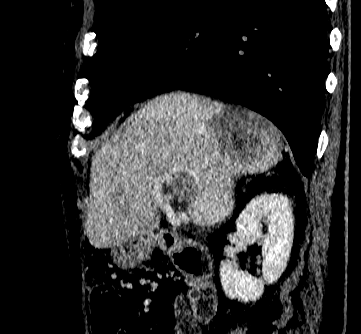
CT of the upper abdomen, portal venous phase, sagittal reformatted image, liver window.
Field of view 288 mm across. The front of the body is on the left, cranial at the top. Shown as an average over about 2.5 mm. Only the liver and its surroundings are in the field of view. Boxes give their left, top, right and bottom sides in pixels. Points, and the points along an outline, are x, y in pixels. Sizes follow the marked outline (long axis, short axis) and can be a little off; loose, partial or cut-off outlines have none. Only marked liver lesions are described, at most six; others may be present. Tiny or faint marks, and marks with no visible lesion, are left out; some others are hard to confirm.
Description: Two marked liver lesions are seen on this plane. (1) 52 x 40 mm hypoattenuating, poorly enhancing mass lesion in the right hepatic lobe, toward the back, subcapsular, outline (226, 105) (237, 105) (238, 107) (244, 108) (249, 112) (257, 115) (261, 120) (263, 155) (260, 160) (252, 163) (239, 163) (220, 152) (215, 133) (210, 124) (210, 120). (2) Poorly enhancing, hypoattenuating focal lesion, in the right hepatic lobe, at (185, 190). Lesion 1 measures about 50 HU against about 80 HU in the liver around it.
Conclusion: Multiple liver lesions in the right lobe, up to 5.2 cm here.